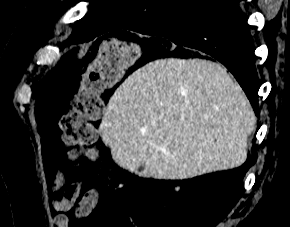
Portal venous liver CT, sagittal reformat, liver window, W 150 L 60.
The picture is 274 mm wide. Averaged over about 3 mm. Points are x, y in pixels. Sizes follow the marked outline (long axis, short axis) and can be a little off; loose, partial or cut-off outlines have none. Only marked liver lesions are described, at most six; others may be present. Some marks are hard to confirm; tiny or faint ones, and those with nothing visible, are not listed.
{"findings": "A hypoattenuating lesion is seen in the right liver lobe; it measures about 0.9 x 0.7 cm on this plane. At this size it is too small to characterize.", "position": "(141, 167).", "impression": "Hypoattenuating lesion, 9 mm, in the right liver lobe."}